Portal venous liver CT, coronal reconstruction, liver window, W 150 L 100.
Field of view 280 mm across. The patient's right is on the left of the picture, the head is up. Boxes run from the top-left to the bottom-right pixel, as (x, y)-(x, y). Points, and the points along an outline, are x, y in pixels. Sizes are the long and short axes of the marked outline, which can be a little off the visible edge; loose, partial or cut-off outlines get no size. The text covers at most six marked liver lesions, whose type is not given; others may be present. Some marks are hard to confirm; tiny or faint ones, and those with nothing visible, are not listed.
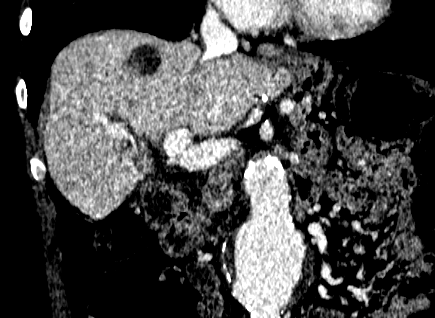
Findings: A hypoattenuating lesion is seen in the liver; it measures about 2.4 x 2.0 cm on this plane. It is hypoattenuating to the liver parenchyma by about 70 HU (45 versus 115 HU). It is partially enhancing, ranging from about 25 to 90 HU. It is well defined. Its bounding box is (124, 43)-(160, 77).
IMPRESSION: Hypoattenuating lesion in the liver, 2.4 cm on this plane.